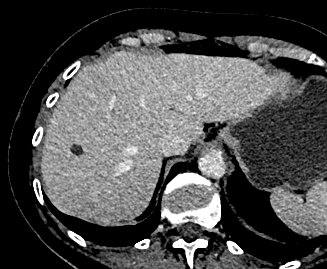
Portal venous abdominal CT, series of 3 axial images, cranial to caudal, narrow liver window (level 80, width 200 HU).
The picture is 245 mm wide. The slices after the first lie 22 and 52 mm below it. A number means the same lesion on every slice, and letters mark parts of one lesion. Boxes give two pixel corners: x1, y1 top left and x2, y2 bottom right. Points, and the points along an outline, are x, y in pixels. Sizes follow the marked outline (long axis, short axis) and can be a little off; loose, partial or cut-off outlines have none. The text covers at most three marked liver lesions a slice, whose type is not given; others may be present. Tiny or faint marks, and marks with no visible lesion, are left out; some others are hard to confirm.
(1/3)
(1) This slice shows a hypoattenuating focal lesion in the right liver lobe, about 1.0 x 0.8 cm. Its attenuation is about 20 HU; the adjacent liver is about 100 HU. It is well circumscribed. Its bounding box is x1=71 y1=144 x2=82 y2=155.
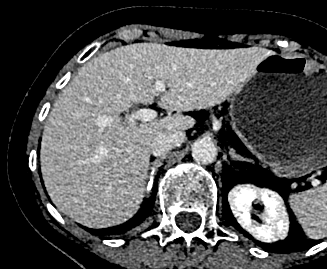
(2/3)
No liver lesion is outlined on this slice. The liver measures about 105 HU.
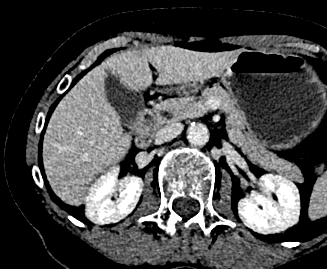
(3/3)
No marked lesion here. Liver attenuation is about 105 HU.
Conclusion: The scan holds one marked liver lesion in the right lobe. It spans 9 mm transverse, 9 mm anteroposterior and 9 mm craniocaudal, volume about 0.37 mL.